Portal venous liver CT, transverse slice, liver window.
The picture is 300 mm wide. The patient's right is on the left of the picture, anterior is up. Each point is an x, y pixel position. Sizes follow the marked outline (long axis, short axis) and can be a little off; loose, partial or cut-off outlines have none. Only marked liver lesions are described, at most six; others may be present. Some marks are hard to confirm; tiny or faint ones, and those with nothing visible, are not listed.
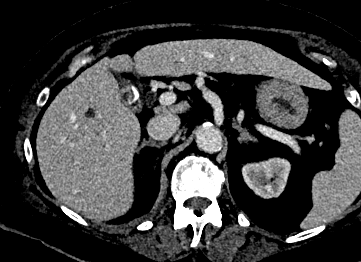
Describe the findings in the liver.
This slice shows a hypoattenuating lesion in the right liver lobe, about 8 mm.
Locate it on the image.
Position: (90, 113).